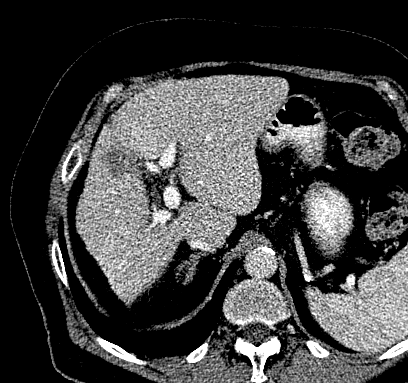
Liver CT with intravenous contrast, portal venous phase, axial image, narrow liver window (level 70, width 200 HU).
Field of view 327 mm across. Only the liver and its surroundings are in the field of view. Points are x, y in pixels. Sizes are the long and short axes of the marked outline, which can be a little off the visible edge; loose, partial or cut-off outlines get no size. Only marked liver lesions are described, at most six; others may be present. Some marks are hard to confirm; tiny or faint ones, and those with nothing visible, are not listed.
Findings: This slice shows a poorly enhancing, hypoattenuating lesion in the right lobe, about 33 by 26 mm. Its attenuation is about 60 HU; the adjacent liver is about 95 HU.
IMPRESSION: Poorly enhancing, hypoattenuating lesion in the right lobe, 3.3 cm on this slice.